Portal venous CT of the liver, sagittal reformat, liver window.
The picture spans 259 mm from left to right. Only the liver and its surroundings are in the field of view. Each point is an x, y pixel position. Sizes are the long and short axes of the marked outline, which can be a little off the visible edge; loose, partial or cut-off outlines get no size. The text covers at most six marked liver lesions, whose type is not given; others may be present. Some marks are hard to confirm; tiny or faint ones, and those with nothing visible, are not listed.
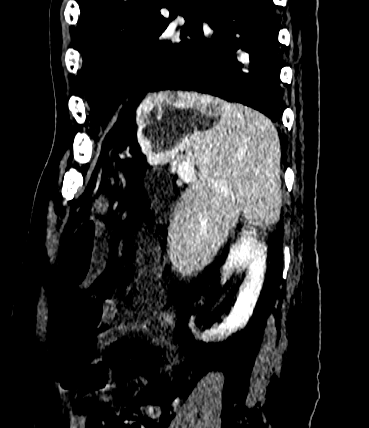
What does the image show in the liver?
This plane shows a large hypoattenuating mass in the right hepatic lobe, abutting the liver capsule.
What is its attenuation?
It is hypoattenuating to the liver parenchyma by about 60 HU (50 versus 110 HU). It is partially enhancing, ranging from about 25 to 120 HU.
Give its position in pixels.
Position: (167, 118).